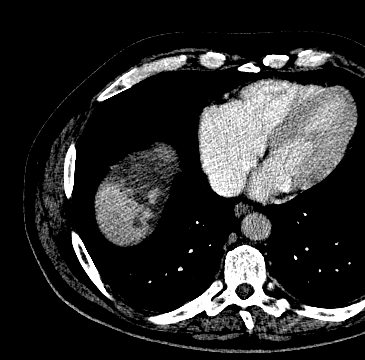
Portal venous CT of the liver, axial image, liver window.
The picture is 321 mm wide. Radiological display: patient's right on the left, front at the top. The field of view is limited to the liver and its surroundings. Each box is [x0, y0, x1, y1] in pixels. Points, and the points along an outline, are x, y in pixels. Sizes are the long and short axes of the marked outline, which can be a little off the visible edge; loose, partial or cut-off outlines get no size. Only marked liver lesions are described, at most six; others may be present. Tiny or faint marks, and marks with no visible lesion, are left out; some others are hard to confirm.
Description: This slice shows at least three marked areas, which belong to at least two liver lesions. (1) Hypoattenuating, poorly enhancing mass, mainly in the right lobe, at (142, 176). (2a) Oval hypoattenuating, poorly enhancing part, 14 by 11 mm, in the right liver lobe, within [132, 213, 143, 228]. (2b) Hypoattenuating part in the right liver lobe, at (150, 220). Lesion 1 measures about 35 HU against about 90 HU in the liver around it.
Conclusion: Multiple liver lesions in the right lobe. All are hypoattenuating to the liver.